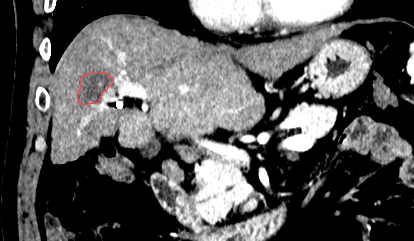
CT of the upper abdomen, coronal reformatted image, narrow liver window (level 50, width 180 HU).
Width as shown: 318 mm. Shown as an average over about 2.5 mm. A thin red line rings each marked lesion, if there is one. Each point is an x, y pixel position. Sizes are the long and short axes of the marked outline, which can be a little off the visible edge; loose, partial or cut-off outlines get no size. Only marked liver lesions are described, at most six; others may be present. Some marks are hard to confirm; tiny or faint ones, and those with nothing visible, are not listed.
{"findings": "Hypoattenuating lesion in the right hepatic lobe, about 30 x 22 mm.", "appearance": "It is hypoattenuating to the liver parenchyma by about 35 HU (35 versus 70 HU).", "impression": "Hypoattenuating lesion in the right hepatic lobe, 3.0 cm on this plane."}